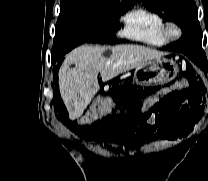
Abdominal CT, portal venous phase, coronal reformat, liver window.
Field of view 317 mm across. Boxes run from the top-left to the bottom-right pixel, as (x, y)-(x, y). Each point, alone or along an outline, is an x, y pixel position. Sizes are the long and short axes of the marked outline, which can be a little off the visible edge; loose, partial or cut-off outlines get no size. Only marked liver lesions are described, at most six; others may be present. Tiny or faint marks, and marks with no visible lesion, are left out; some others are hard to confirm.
Description: This plane shows at least two marked liver lesions. (1) Rounded hypoattenuating, poorly enhancing focal lesion, 16 by 14 mm, in the left lobe, outline (106, 49) (110, 49) (111, 50) (111, 54) (109, 56) (109, 57) (104, 57) (104, 56) (102, 54) (103, 51). (2) 9 by 7 mm hypoattenuating lesion in the liver, outline (70, 64) (74, 64) (74, 66) (73, 67) (70, 67) (69, 66). At this size, lesion 2 is too small to characterize. Lesion 1 measures about 40 HU against about 95 HU in the liver around it.
Conclusion: Multiple liver lesions, up to 1.6 cm here.